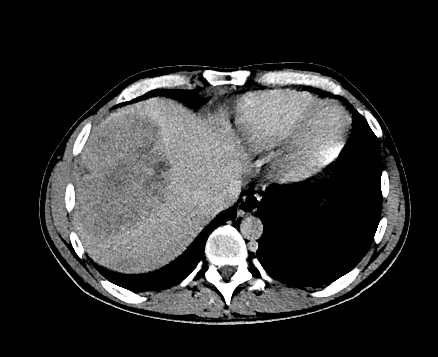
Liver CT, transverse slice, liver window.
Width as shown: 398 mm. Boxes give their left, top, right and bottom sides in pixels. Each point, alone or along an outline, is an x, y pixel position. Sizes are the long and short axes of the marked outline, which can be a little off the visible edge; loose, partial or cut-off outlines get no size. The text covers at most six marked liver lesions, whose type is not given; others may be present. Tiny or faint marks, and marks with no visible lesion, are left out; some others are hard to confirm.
{"findings": "There is an ovoid mildly hypoattenuating lesion mainly in the right lobe, measuring about 121 x 79 mm.", "appearance": "Its attenuation is about 60 HU; the adjacent liver is about 75 HU.", "position": "Its edge follows (126, 112) (143, 114) (153, 120) (158, 126) (158, 146) (170, 165) (169, 183) (165, 190) (164, 201) (157, 203) (147, 215) (134, 225) (124, 227) (118, 232) (104, 237) (95, 238) (87, 233) (82, 226) (81, 220) (85, 210) (79, 199) (79, 186) (96, 140) (117, 116).", "impression": "Ovoid mildly hypoattenuating lesion mainly in the right lobe, 12.1 cm on this slice."}